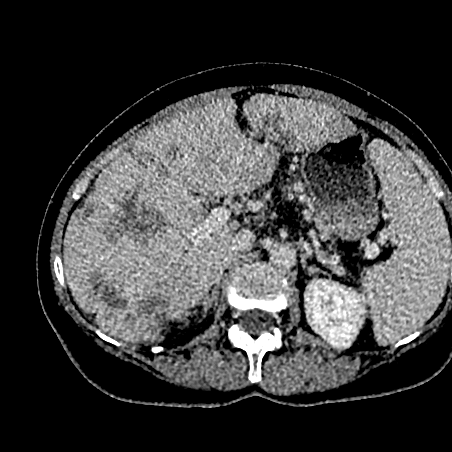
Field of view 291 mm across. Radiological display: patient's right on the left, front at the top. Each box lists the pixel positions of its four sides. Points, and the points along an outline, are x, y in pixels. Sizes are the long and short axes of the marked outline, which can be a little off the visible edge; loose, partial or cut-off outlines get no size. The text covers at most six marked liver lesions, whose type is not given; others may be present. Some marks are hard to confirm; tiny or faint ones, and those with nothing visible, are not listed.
CT of the upper abdomen with intravenous contrast, portal venous phase, axial image, narrow liver window (level 70, width 200 HU).
Description: There are at least seven marked areas on this slice; they are parts of at least five liver lesions. (1a) 42 by 34 mm hypoattenuating part in the right liver lobe, outline (123, 190) (136, 192) (141, 199) (154, 205) (165, 218) (165, 229) (145, 243) (139, 242) (127, 236) (121, 237) (115, 242) (112, 242) (106, 238) (103, 232) (106, 216) (113, 208) (115, 199). (2a) Hypoattenuating part in the right liver lobe, at (151, 312). (2b) 31 by 18 mm oval poorly enhancing, hypoattenuating part in the right lobe, outline (94, 274) (100, 274) (117, 285) (127, 299) (128, 306) (124, 309) (114, 309) (94, 302) (89, 295) (89, 281). (3) Hypoattenuating focal lesion in the left lobe, at (271, 127). This slice passes near its lower end. (1b) 12 by 10 mm poorly enhancing, hypoattenuating part in the right hepatic lobe, outline (87, 205) (92, 205) (96, 209) (97, 214) (88, 220) (83, 220) (80, 214). (4) 8 mm hypoattenuating focal lesion in the liver, outline (172, 146) (178, 149) (178, 153) (175, 157) (168, 154) (168, 150). Lesion 4 is too small to characterize. Part 1a is hypoattenuating to the liver parenchyma by about 35 HU (60 versus 95 HU). It is partially enhancing, ranging from about 30 to 90 HU.
Impression: Multiple liver lesions in both lobes. All are hypoattenuating to the liver.